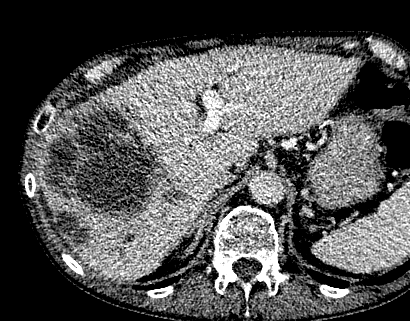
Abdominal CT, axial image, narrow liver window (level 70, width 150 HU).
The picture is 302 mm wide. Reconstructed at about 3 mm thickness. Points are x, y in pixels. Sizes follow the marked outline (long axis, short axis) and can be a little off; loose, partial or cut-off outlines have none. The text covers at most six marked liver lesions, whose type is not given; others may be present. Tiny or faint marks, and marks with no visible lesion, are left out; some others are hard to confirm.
One marked liver lesion appears as three separate parts on this slice. (1a) Hypoattenuating part, 89 x 82 mm, in the right lobe, at (104, 163). (1b) Hypoattenuating part, 29 x 18 mm, in the right lobe, toward the back, at (65, 224). (1c) 13 x 10 mm ovoid hypoattenuating part in the right hepatic lobe, at (173, 195). Part 1a's attenuation is about 35 HU; the adjacent liver is about 85 HU.